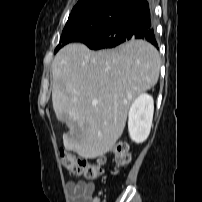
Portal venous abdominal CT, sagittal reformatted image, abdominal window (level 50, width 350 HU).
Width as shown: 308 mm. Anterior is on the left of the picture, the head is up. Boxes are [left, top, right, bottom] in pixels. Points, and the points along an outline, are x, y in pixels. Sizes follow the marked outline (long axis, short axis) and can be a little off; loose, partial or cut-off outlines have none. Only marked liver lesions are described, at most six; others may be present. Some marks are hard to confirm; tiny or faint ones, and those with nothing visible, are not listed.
FINDINGS: Two marked liver lesions are seen on this plane. (1) Lobulated hypoattenuating lesion in the right hepatic lobe, toward the front, 57 x 39 mm overall, outline 60,113 67,113 68,115 71,118 74,119 75,121 78,119 79,121 85,121 88,123 88,136 82,143 74,143 69,141 69,139 67,136 67,133 70,129 67,123 61,121 58,117. (2) Lobulated hypoattenuating lesion, mostly in the right hepatic lobe, at (60, 83). Lesion 1 is hypoattenuating to the liver parenchyma by about 25 HU (65 versus 90 HU). Its outline is notched, as when neighboring lesions touch.
IMPRESSION: Multiple liver lesions in the right lobe.